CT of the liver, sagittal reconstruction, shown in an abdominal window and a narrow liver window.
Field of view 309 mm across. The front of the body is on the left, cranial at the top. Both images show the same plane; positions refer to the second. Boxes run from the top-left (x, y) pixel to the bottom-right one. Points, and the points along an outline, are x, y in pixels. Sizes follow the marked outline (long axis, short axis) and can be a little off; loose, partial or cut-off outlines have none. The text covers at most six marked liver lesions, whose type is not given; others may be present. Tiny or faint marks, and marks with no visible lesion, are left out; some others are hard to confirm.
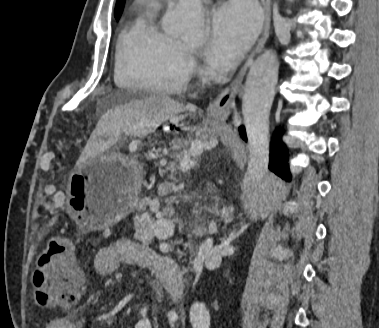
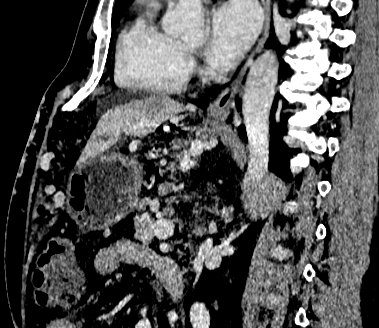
Findings: This plane shows a mildly hypoattenuating lesion in the liver. It is hypoattenuating to the liver parenchyma by about 15 HU (60 versus 75 HU). Location on the image: (153, 103).
Impression: Mildly hypoattenuating lesion in the liver on this plane.